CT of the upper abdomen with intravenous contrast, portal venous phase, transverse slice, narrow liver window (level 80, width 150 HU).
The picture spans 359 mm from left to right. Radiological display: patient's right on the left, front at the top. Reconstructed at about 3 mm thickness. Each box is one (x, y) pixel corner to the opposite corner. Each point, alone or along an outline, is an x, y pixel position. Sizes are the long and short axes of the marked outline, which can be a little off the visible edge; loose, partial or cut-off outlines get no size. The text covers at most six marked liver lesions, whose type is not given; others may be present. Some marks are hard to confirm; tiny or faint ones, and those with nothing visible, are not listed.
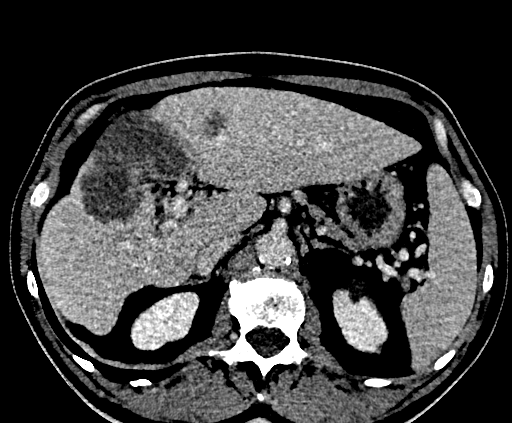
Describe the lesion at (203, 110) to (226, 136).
Hypoattenuating, poorly enhancing focal lesion mostly in the left hepatic lobe, about 20 x 15 mm. It measures about 60 HU against about 95 HU in the liver around it.
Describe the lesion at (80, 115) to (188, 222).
Poorly enhancing, hypoattenuating lesion mainly in the right lobe, about 82 x 54 mm. Its attenuation is about 40 HU; the adjacent liver is about 90 HU.